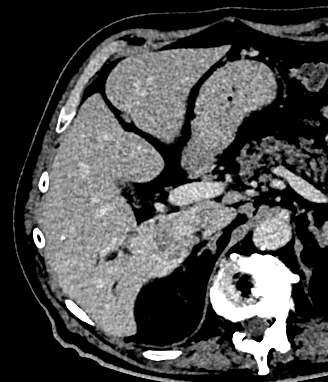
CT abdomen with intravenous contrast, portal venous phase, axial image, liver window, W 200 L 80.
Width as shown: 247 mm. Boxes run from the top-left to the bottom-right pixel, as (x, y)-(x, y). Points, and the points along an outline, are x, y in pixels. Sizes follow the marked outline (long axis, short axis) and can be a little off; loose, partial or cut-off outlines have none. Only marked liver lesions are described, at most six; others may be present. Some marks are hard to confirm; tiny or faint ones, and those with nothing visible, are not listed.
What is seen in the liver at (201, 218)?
Mildly hypoattenuating lesion in the liver. Its attenuation is about 90 HU; the adjacent liver is about 105 HU.
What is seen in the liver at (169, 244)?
Hypoattenuating lesion in the right liver lobe, about 29 by 20 mm. It measures about 90 HU against about 110 HU in the liver around it.